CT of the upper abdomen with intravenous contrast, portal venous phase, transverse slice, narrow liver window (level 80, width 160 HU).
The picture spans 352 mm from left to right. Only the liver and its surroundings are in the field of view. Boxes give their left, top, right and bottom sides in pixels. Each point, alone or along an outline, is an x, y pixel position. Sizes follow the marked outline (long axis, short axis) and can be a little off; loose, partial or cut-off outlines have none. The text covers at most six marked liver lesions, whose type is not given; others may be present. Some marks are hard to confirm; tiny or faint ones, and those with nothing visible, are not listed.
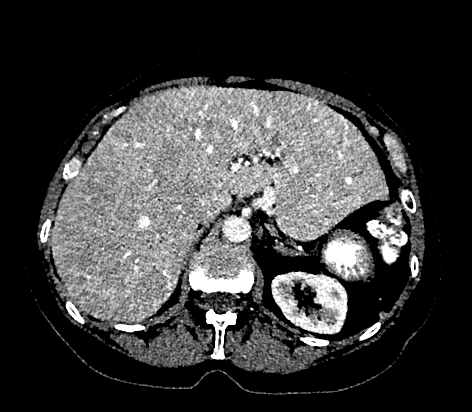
- Findings: There is a faintly hypoattenuating focal lesion in the right hepatic lobe, posteriorly. This slice passes near its upper end.
- Appearance: It measures about 90 HU against about 100 HU in the liver around it.
- Position: (153, 283).
- Impression: Faintly hypoattenuating focal lesion in the right hepatic lobe.